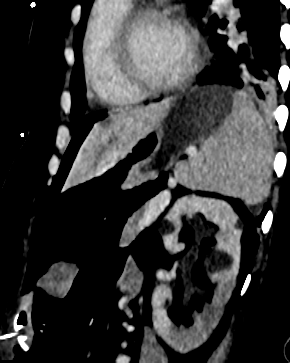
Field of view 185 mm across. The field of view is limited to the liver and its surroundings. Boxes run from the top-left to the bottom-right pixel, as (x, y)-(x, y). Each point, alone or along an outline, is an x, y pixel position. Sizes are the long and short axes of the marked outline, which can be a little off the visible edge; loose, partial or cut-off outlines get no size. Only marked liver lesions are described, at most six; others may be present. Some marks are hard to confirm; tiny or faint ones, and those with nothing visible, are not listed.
Liver CT, portal venous phase, sagittal reformat, liver window, W 180 L 90.
Findings: Hypoattenuating focal lesion in the left hepatic lobe, subcapsular, about 0.9 x 0.5 cm. At this size it is too small to characterize. It lies within (101, 119)-(114, 126).
Impression: Hypoattenuating focal lesion, 9 mm, in the left hepatic lobe.